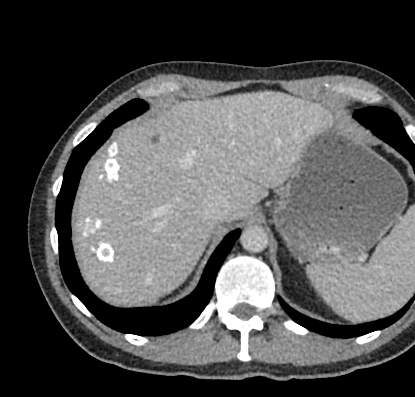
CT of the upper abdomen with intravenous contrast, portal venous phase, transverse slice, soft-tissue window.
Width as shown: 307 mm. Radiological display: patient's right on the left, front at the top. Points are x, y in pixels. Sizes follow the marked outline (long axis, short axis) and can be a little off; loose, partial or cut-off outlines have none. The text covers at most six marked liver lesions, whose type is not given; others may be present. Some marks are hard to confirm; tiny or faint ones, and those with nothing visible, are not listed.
FINDINGS: Five marked liver lesions are seen on this slice. (1) Oval markedly hyperattenuating lesion, 1.6 x 1.0 cm, in the right lobe, at (112, 168). (2) Rounded hyperattenuating lesion, 1.3 x 1.3 cm, in the right liver lobe, posteriorly, at (104, 253). (3) Hyperattenuating lesion, in the right hepatic lobe, at (91, 223). (4) 0.6 cm hypoattenuating lesion in the liver, at (155, 139). (5) Hyperattenuating lesion, in the right lobe, anteriorly, at (112, 147). At this size, lesion 4 is too small to characterize. A markedly hyperattenuating focus of over 300 HU lies within lesion 1.
Summary: Five liver lesions on this slice.